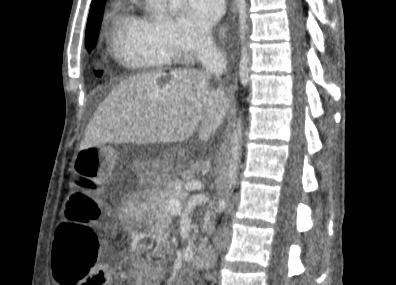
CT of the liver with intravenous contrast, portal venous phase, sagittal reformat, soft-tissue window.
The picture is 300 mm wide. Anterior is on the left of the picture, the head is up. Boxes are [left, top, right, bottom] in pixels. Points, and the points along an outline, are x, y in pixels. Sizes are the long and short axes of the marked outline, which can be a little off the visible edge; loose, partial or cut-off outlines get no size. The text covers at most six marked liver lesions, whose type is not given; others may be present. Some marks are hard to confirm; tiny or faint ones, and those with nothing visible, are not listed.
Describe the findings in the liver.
This plane shows a poorly enhancing, hypoattenuating focal lesion in the left hepatic lobe, about 1.3 x 1.0 cm.
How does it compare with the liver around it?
It is hypoattenuating to the liver parenchyma by about 70 HU (50 versus 120 HU). Its margin is well defined.
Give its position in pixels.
Outline: 164,71 168,71 171,75 171,79 170,82 166,85 160,86 157,78.